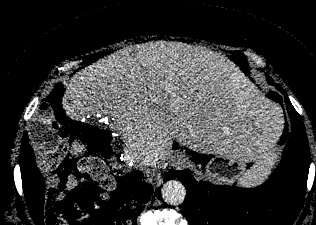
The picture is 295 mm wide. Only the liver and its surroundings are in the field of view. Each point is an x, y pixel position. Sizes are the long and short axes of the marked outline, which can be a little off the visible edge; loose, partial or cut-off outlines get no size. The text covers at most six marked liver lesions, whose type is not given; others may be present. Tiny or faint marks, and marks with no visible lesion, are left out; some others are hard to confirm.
CT abdomen, portal venous phase, axial slice, liver window, W 180 L 80.
- Findings: A hypoattenuating lesion is seen in the liver; it measures about 10 x 8 mm on this slice.
- Appearance: It is hypoattenuating to the liver parenchyma by about 25 HU (65 versus 90 HU).
- Position: It lies at (133, 52).
- Impression: Hypoattenuating lesion, 1.0 cm, in the liver.